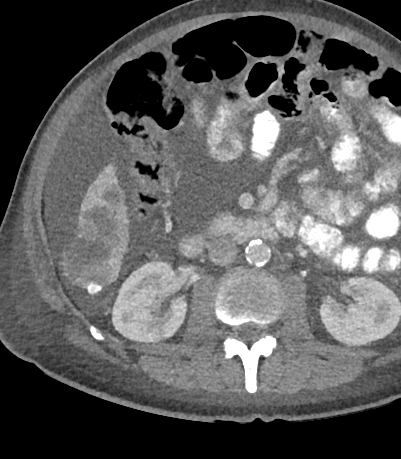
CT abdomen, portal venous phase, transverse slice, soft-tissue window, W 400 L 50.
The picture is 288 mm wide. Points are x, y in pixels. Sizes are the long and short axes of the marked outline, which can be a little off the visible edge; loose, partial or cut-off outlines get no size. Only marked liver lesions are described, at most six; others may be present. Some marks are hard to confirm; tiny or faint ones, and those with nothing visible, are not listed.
This slice shows two marked areas that join into one lesion outside it. (1a) Large part, in the right hepatic lobe, at (85, 257). (1b) 13 by 12 mm rounded poorly enhancing, hypoattenuating part in the right lobe, at (113, 197). Part 1a is partially enhancing, ranging from about 15 to 85 HU.